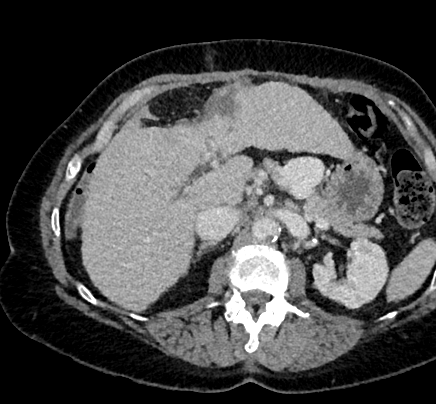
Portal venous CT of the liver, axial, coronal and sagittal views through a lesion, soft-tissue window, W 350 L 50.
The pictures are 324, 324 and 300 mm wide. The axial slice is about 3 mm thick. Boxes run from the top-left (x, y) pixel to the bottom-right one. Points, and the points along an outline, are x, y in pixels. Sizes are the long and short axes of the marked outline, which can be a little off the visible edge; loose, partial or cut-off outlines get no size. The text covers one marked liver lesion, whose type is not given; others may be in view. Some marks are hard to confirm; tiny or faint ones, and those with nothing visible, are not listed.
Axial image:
A rounded poorly enhancing, hypoattenuating lesion is seen in the left liver lobe; it measures about 23 x 21 mm on this slice. It measures about 40 HU against about 105 HU in the liver around it. Its edge follows 227,91 233,92 234,97 239,105 239,108 232,119 219,116 214,113 209,107 209,101 213,96.
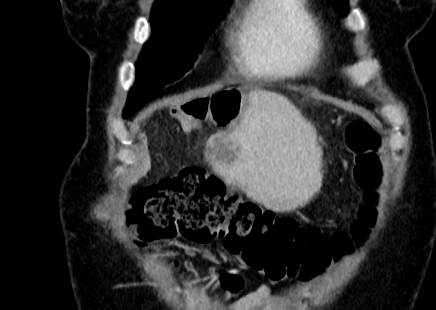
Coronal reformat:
24 x 22 mm. Outline: 217,136 228,136 234,140 240,147 235,161 230,165 222,165 221,163 214,161 209,154 209,148 212,140 214,137.
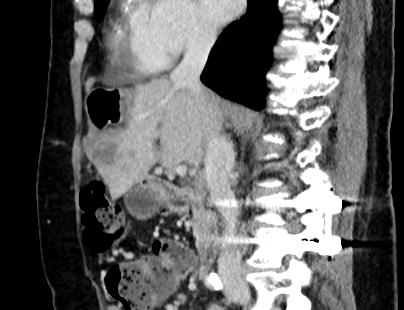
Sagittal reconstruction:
Position: (105, 151).
Summary: Rounded poorly enhancing, hypoattenuating lesion in the left liver lobe.